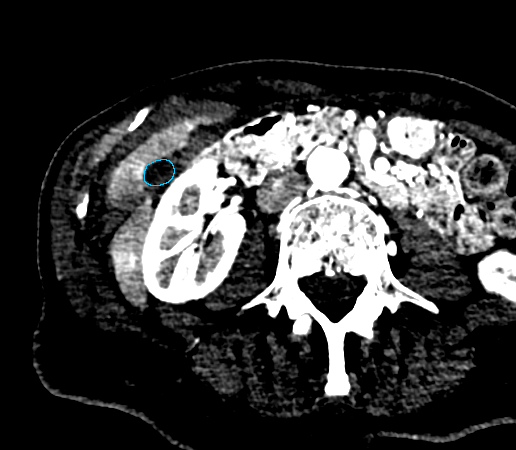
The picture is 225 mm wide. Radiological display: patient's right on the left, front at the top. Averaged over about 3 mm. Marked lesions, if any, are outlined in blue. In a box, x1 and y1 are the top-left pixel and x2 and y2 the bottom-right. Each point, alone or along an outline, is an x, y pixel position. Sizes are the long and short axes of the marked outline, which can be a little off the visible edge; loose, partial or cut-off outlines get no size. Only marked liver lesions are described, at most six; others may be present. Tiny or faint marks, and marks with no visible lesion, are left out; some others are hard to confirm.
CT abdomen, axial slice, liver window.
On this image: Ovoid hypoattenuating lesion in the right liver lobe, about 1.4 x 1.0 cm. It measures about 40 HU against about 125 HU in the liver around it. Its margin is well defined.
Conclusion: Ovoid hypoattenuating lesion in the right liver lobe, up to 1.4 cm here.